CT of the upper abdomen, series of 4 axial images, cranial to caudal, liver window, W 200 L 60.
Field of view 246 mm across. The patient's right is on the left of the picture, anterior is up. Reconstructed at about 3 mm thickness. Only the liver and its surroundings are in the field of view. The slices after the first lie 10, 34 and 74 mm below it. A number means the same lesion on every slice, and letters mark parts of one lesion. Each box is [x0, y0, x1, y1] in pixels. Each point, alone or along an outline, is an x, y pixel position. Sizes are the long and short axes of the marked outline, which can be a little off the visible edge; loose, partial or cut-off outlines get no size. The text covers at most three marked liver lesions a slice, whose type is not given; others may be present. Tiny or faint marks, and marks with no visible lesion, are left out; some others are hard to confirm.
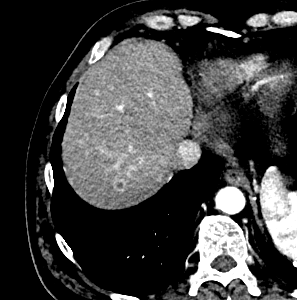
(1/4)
(1) Hypoattenuating lesion in the right lobe. It lies at (119, 185).
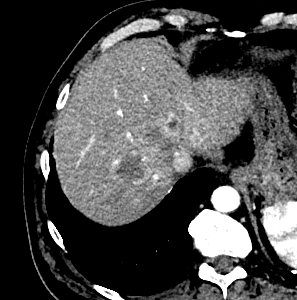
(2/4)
This slice shows three marked areas that join into one lesion outside it. (2a) Hypoattenuating part, in the right hepatic lobe, at (130, 168). This slice passes near its upper end. (2b) Hypoattenuating part, in the liver, at (154, 134). It is larger on the slices below. (2c) Hypoattenuating part in the liver, at (173, 124). It is larger on the slices below. Part 2a's attenuation is about 45 HU; the adjacent liver is about 75 HU.
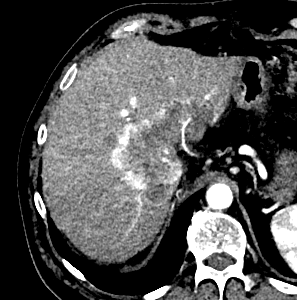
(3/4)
(2) This slice shows a large hypoattenuating lesion in the liver. It is hypoattenuating to the liver parenchyma by about 20 HU (60 versus 80 HU). It is heterogeneous, ranging from about 30 to 95 HU. Position: (180, 124).
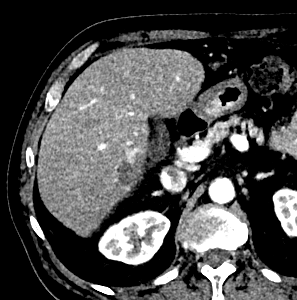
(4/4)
(2) There is a hypoattenuating lesion in the right liver lobe. This slice passes near its lower end. Its attenuation is about 40 HU; the adjacent liver is about 70 HU. Position: (127, 171).
IMPRESSION: Marked liver lesions in both lobes, with areas that join one another between slices.